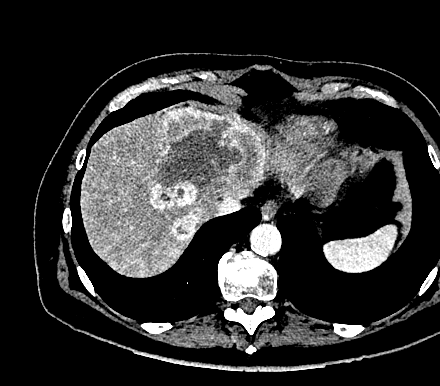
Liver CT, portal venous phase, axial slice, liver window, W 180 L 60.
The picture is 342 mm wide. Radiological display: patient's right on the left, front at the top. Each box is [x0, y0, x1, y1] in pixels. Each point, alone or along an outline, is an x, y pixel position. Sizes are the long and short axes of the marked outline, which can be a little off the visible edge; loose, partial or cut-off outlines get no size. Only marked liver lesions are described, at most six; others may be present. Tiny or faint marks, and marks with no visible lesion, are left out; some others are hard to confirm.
FINDINGS: This slice shows two marked areas that join into one lesion outside it. (1a) Large lobulated part with heterogeneous contrast enhancement, in the liver, at (204, 154). (1b) 25 x 16 mm oval hyperattenuating part mostly in the right hepatic lobe, subcapsular, outline 187,210 192,210 195,212 198,217 198,221 192,235 188,239 181,240 177,238 174,234 174,225 176,221. Part 1a enhances only in part, measuring from about 25 to 125 HU. Its outline is notched, as when neighboring lesions touch.